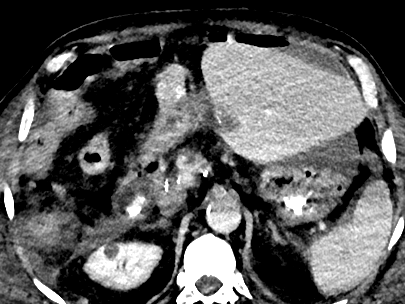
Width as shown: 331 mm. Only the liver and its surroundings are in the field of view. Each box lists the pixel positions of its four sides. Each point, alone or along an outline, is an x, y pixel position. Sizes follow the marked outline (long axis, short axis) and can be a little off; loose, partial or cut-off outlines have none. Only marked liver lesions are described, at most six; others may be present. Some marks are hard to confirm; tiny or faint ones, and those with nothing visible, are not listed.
CT abdomen, transverse slice, narrow liver window (level 40, width 160 HU).
This slice shows a lesion in the liver, about 17 by 14 mm. Its bounding box is left=219, top=115, right=238, bottom=133.